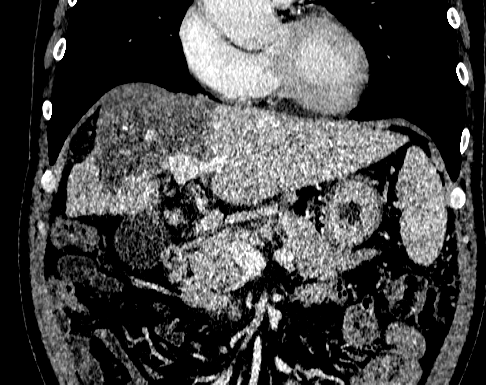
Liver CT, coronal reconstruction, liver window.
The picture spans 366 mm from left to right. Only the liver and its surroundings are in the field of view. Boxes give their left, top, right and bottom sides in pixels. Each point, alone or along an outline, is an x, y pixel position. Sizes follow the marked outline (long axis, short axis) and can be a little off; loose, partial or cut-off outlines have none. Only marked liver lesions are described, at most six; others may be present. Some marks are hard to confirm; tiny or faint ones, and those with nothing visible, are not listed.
A large hypoattenuating mass lesion is seen mostly in the right hepatic lobe, subcapsular. It measures about 40 HU against about 75 HU in the liver around it. Position: (133, 140).